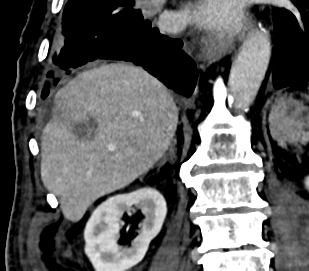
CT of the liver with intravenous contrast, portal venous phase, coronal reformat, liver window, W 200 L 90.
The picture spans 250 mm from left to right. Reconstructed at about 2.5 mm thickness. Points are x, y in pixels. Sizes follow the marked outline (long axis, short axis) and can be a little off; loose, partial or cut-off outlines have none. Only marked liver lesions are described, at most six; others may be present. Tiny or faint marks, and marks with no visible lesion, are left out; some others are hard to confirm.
Description: A hypoattenuating focal lesion is seen in the right hepatic lobe. Its attenuation is about 70 HU; the adjacent liver is about 105 HU. Location on the image: (84, 127).
IMPRESSION: Hypoattenuating focal lesion in the right hepatic lobe on this plane.